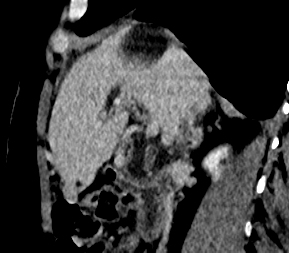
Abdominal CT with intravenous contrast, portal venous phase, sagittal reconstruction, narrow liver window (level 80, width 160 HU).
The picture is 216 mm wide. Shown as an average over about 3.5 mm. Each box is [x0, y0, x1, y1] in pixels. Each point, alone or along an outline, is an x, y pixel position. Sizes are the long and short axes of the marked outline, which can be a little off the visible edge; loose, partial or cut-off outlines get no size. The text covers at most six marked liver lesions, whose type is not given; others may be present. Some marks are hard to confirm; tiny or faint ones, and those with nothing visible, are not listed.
Two marked liver lesions are seen on this plane. (1) Rounded hypoattenuating lesion, 4.0 x 3.4 cm, in the liver, subcapsular, outline 136,23 148,23 155,25 156,27 162,29 168,37 168,43 165,50 159,58 148,67 135,65 134,63 126,63 118,54 119,45 123,36. (2) Hypoattenuating lesion, 0.6 cm, in the liver, within [75, 180, 82, 187]. At this size, lesion 2 is too small to characterize. Lesion 1 is hypoattenuating to the liver parenchyma by about 80 HU (15 versus 95 HU). Its attenuation is heterogeneous, from about 0 to 65 HU.